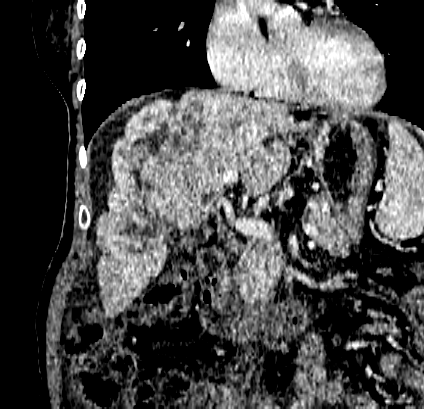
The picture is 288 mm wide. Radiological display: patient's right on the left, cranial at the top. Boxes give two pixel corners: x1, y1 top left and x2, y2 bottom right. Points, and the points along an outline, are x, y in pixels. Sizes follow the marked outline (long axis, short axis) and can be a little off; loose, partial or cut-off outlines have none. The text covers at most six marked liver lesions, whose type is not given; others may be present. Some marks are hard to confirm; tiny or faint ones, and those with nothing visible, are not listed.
Portal venous abdominal CT, coronal reconstruction, liver window.
{"findings": "This plane shows three marked areas that join into one lesion outside it. (1a) Large lobulated hypoattenuating part mostly in the right hepatic lobe, at (165, 138). (1b) Lobulated hypoattenuating, poorly enhancing part, in the right liver lobe, at (138, 234). (1c) Hypoattenuating, poorly enhancing part in the right hepatic lobe, at (153, 220).", "appearance": "Part 1a measures about 75 HU against about 95 HU in the liver around it. It enhances only in part, measuring from about 30 to 110 HU. It could be a cluster of lesions or two adjacent lesions that have merged."}